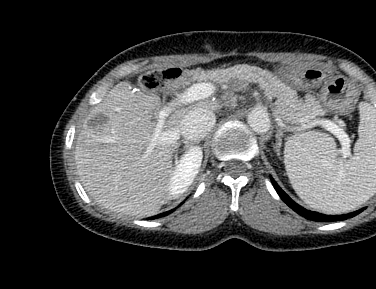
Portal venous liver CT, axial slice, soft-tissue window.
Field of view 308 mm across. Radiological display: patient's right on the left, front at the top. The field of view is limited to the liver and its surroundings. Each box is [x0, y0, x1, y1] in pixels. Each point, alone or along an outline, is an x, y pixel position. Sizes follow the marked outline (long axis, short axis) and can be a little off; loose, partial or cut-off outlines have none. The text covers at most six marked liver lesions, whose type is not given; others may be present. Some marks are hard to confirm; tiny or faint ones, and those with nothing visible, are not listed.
On this image: There is a round hypoattenuating, poorly enhancing lesion in the right hepatic lobe, measuring about 1.8 x 1.5 cm. Its attenuation is about 55 HU; the adjacent liver is about 120 HU. Its margin is well defined. Its edge follows 99,112 103,113 108,118 108,120 103,129 98,131 89,127 87,122 93,114.
Conclusion: Round hypoattenuating, poorly enhancing lesion, 1.8 cm, in the right hepatic lobe.